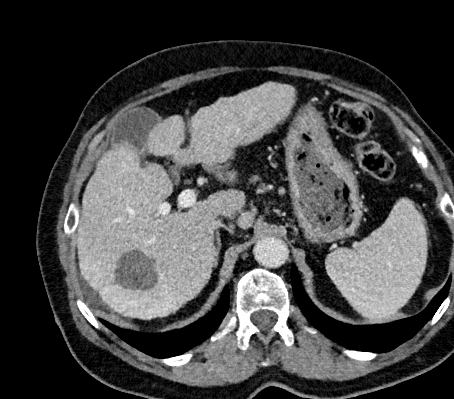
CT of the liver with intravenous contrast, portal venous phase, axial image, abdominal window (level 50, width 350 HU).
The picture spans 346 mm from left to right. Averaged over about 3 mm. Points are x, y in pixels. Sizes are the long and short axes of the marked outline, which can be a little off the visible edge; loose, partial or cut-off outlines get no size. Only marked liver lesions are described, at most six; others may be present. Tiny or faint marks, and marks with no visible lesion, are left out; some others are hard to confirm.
- Findings: A hypoattenuating lesion is seen in the right liver lobe, toward the back; it measures about 34 by 31 mm on this slice.
- Appearance: It measures about 30 HU against about 115 HU in the liver around it. It is well defined.
- Impression: Hypoattenuating lesion in the right liver lobe, up to 3.4 cm here.